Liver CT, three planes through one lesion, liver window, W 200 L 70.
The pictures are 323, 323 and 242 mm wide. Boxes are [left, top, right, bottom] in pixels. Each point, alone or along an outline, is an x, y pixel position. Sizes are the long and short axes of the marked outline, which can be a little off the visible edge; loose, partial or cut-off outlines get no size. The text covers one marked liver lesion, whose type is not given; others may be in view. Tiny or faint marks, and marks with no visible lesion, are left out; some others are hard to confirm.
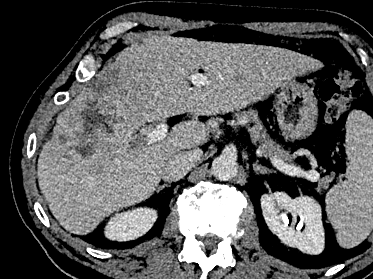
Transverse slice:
This slice shows a hypoattenuating focal lesion in the right liver lobe, about 1.7 x 1.4 cm. Its attenuation is about 60 HU; the adjacent liver is about 90 HU. Outline: 137,133 141,133 145,136 146,144 145,146 141,148 133,149 130,147 129,142 132,137.
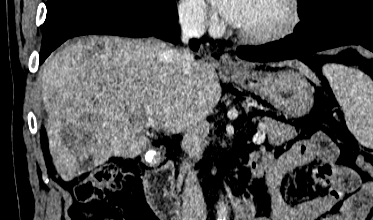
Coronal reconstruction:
1.8 x 1.6 cm. Outline: 132,110 139,110 145,113 147,119 143,127 138,128 134,127 131,124 129,120 129,113.
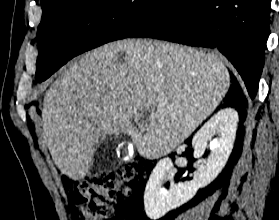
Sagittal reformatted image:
It lies at (142, 119).
Impression: Hypoattenuating focal lesion in the right liver lobe.